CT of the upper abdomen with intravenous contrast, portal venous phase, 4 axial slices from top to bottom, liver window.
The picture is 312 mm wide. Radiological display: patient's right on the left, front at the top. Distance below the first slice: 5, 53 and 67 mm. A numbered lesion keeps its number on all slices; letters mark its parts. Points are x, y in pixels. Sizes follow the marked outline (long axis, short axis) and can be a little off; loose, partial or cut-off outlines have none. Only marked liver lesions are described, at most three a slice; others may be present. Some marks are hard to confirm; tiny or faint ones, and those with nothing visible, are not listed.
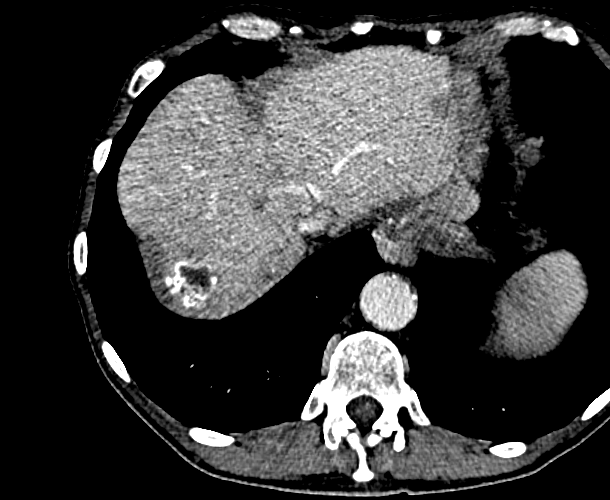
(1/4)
Three marked liver lesions are seen on this slice. (1) Lesion in the right lobe, at (187, 284). (2) Hypoattenuating lesion, 11 by 10 mm, in the left liver lobe, at (441, 108). (3) Rounded hypoattenuating focal lesion, 10 by 8 mm, in the liver, at (259, 202). Lesion 1's attenuation is heterogeneous.
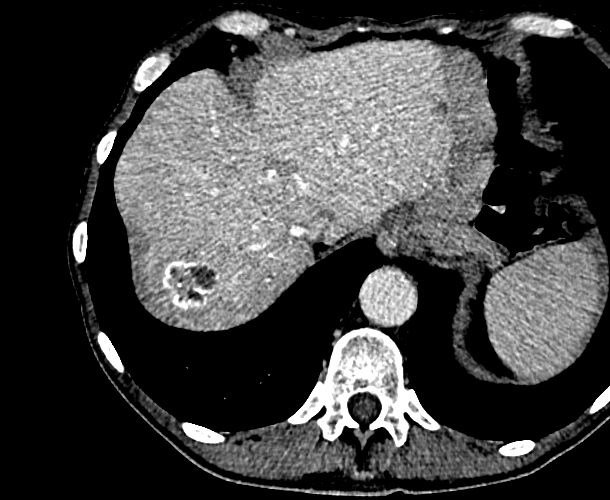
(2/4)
Two marked liver lesions are seen on this slice. (1) 28 by 24 mm heterogeneous focal lesion in the right lobe, at (184, 287). (2) Hypoattenuating focal lesion, 8 mm, in the left hepatic lobe, at (441, 108).
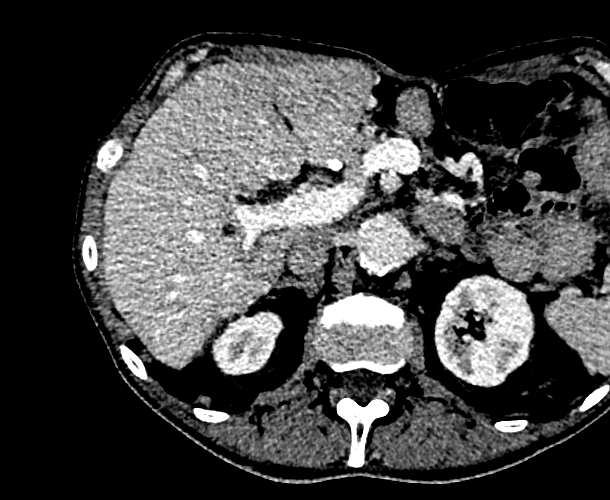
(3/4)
(4) Hypoattenuating lesion in the right liver lobe, about 5 mm. It is too small to characterize. Position: (227, 231).
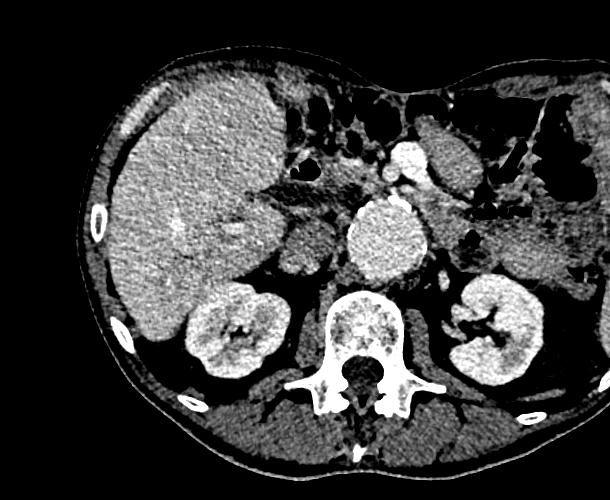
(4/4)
No marked lesion here. The liver measures about 100 HU.
IMPRESSION: The scan holds four marked liver lesions in both lobes.